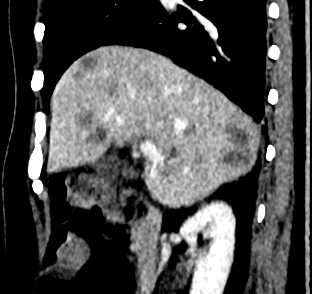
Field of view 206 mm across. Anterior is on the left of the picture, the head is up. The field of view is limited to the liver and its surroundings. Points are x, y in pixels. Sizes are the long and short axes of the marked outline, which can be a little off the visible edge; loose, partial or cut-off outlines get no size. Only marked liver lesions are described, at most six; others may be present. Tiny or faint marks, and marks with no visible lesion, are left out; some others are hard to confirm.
CT of the upper abdomen, portal venous phase, sagittal reconstruction, narrow liver window (level 70, width 180 HU).
Five focal liver lesions are marked on this plane. (1) 3.3 x 2.3 cm poorly enhancing, hypoattenuating mass lesion in the right hepatic lobe, posteriorly, at (237, 153). (2) Lobulated poorly enhancing, hypoattenuating focal lesion in the liver, 2.7 x 1.4 cm overall, at (98, 134). (3) 1.1 x 1.0 cm hypoattenuating, poorly enhancing lesion in the liver, subcapsular, at (87, 63). (4) Hypoattenuating focal lesion, 0.8 cm, in the right liver lobe, at (172, 153). (5) 0.6 cm hypoattenuating lesion in the liver, at (112, 89). Lesion 4 is too small to characterize. Lesion 1 is hypoattenuating to the liver parenchyma by about 40 HU (55 versus 95 HU).